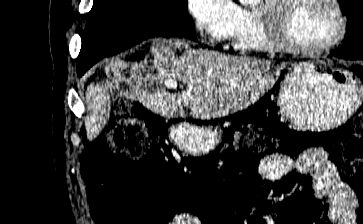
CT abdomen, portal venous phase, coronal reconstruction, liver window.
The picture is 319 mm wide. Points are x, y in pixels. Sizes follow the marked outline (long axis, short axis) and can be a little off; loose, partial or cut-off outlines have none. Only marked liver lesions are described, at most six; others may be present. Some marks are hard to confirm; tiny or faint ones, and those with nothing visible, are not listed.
There are three marked areas on this plane; they are parts of two liver lesions. (1a) Hypoattenuating part mainly in the right lobe, at (137, 71). (1b) Hypoattenuating part in the liver, at (179, 50). (2) 9 x 7 mm hypoattenuating lesion in the liver, at (186, 110). At this size, lesion 2 is too small to characterize. Part 1a's attenuation is about 60 HU; the adjacent liver is about 90 HU. Its attenuation is heterogeneous.